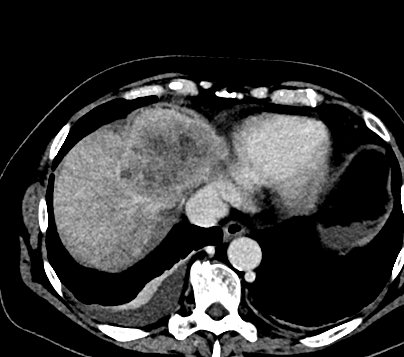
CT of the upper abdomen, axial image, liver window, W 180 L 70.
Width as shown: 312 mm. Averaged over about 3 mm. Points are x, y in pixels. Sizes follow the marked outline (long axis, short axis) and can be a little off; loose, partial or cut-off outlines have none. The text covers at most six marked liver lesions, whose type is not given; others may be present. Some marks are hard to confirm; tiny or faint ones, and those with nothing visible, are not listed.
{"findings": "There is a large hypoattenuating lesion in the liver.", "appearance": "It is hypoattenuating to the liver parenchyma by about 25 HU (60 versus 85 HU).", "position": "It lies at (167, 158).", "impression": "Large hypoattenuating lesion in the liver."}